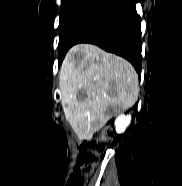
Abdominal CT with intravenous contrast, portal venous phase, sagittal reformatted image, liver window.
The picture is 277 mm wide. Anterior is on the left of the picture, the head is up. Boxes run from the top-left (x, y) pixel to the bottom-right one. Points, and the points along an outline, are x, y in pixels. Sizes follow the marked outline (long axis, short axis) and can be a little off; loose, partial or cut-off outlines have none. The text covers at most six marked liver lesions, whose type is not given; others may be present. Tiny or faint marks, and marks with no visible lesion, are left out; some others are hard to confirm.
FINDINGS: This plane shows seven marked areas, which belong to six liver lesions. (1) 2.7 x 1.8 cm oval hypoattenuating lesion in the right hepatic lobe, outline 115,104 118,104 120,106 120,111 119,112 115,113 114,115 112,115 111,116 107,116 105,115 104,112 105,111 105,108 106,106 114,105. (2) Hypoattenuating lesion, 2.7 x 1.7 cm, in the right liver lobe, outline 111,80 115,81 116,83 116,90 117,91 117,95 113,97 111,97 107,95 107,93 106,92 107,91 107,89 109,87 109,81. (3) Hypoattenuating lesion, 2.2 x 2.0 cm, in the right liver lobe, outline 81,88 85,89 85,90 88,93 88,97 85,101 79,101 76,97 76,93 78,89 80,89. (4a) Hypoattenuating part in the right lobe, at (77, 56). Only its margin lies in this plane. (5) Faintly hypoattenuating lesion, in the right hepatic lobe, at (95, 124). (4b) Slightly hypoattenuating part in the right liver lobe, at (87, 63). This plane passes near its edge. Lesion 1 is hypoattenuating to the liver parenchyma by about 25 HU (85 versus 110 HU).
IMPRESSION: Multiple liver lesions in the right lobe. All are hypoattenuating to the liver.